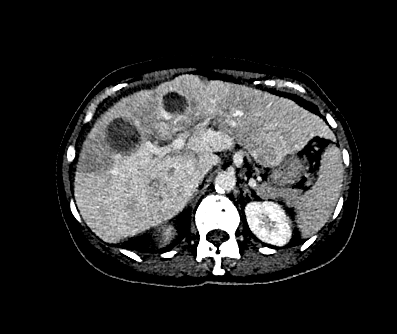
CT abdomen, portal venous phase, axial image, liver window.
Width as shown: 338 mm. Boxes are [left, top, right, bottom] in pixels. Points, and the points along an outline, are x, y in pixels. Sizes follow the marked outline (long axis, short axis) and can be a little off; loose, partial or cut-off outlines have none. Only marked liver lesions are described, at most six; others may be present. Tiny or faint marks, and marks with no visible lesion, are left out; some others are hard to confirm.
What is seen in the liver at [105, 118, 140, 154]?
Round hypoattenuating, poorly enhancing lesion in the right lobe, about 33 x 30 mm. It measures about 50 HU against about 100 HU in the liver around it.
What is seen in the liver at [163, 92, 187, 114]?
Rounded hypoattenuating lesion in the liver, about 22 x 19 mm. It measures about 40 HU against about 105 HU in the liver around it. It is well circumscribed.